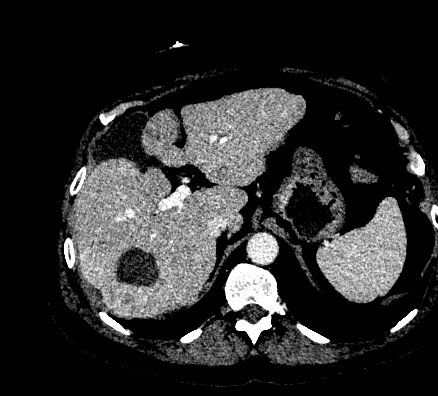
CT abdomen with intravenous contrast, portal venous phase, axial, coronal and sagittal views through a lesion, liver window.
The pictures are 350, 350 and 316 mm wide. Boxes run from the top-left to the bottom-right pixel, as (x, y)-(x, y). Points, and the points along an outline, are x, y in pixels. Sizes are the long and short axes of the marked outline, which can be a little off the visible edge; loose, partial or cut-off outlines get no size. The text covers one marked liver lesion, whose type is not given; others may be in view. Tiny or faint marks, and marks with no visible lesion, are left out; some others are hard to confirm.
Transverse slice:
A round hypoattenuating mass is seen in the right liver lobe, posteriorly; it measures about 3.5 x 3.1 cm on this slice. It measures about 30 HU against about 105 HU in the liver around it. Its margin is well defined. Location on the image: (116, 248)-(158, 285).
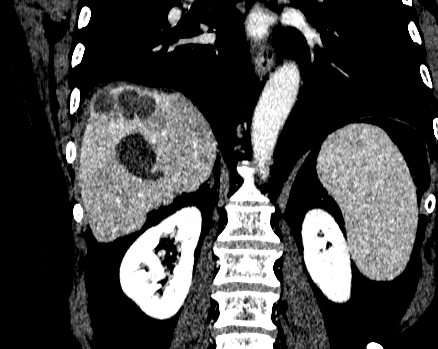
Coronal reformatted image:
4.4 x 2.8 cm. Position: (116, 133)-(161, 179).
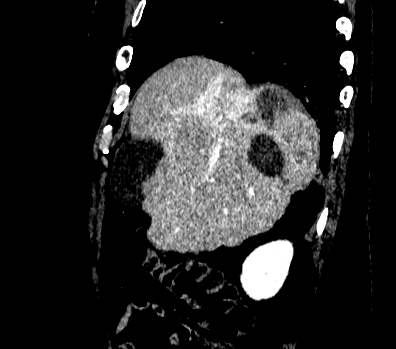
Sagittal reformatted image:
3.8 x 2.7 cm. Position: (248, 134)-(283, 177).
IMPRESSION: The lesion is 3.8 x 3.0 x 3.8 cm in extent (transverse x anteroposterior x craniocaudal), about 19 mL.